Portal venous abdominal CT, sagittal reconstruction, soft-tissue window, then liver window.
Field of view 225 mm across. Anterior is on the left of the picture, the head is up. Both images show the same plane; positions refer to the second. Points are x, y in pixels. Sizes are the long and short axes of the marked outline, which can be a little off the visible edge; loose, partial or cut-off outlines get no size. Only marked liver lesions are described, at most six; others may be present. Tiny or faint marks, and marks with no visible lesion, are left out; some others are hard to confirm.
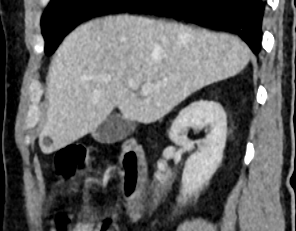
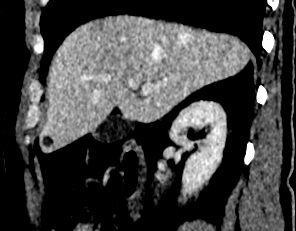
On this image: A hypoattenuating lesion is seen in the liver; it measures about 9 mm on this plane. It lies at (47, 141).
Impression: Hypoattenuating lesion in the liver, 9 mm on this plane.